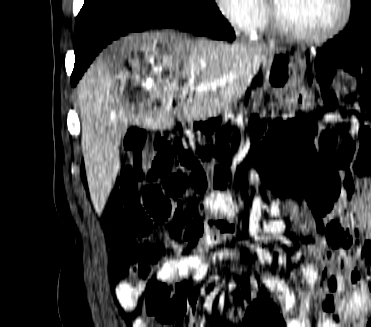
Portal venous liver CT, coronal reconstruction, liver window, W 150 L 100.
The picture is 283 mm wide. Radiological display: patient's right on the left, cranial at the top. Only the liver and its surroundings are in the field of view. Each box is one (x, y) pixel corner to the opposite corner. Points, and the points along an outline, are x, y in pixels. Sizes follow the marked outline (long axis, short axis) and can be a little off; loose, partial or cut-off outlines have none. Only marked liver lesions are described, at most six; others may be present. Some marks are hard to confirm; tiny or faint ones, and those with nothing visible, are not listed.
A large lobulated slightly hypoattenuating mass lesion is seen mainly in the right lobe. It measures about 95 HU against about 110 HU in the liver around it. It enhances unevenly, from about 55 to 140 HU. It may consist of adjoining lesions. It lies at (146, 66).